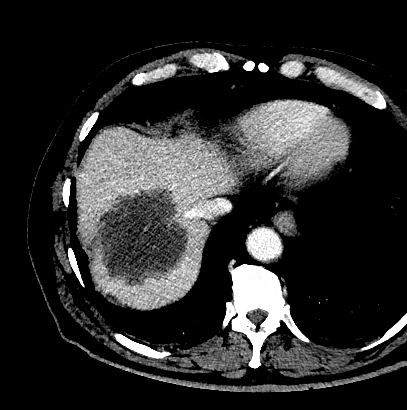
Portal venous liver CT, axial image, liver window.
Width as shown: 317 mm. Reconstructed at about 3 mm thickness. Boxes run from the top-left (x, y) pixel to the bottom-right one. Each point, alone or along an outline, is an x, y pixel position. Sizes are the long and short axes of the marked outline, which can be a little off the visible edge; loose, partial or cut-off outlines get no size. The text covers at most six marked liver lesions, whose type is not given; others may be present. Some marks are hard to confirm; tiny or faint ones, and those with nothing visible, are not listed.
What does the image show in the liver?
A hypoattenuating lesion is seen in the right hepatic lobe; it measures about 80 by 70 mm on this slice.
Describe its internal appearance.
It is hypoattenuating to the liver parenchyma by about 65 HU (30 versus 95 HU).
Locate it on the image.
Its edge follows 155,189 165,190 169,193 174,205 174,217 186,232 186,247 177,265 164,275 150,276 140,283 129,284 108,273 103,261 101,246 96,238 97,226 101,217 118,198.